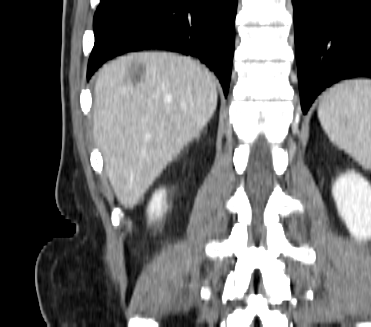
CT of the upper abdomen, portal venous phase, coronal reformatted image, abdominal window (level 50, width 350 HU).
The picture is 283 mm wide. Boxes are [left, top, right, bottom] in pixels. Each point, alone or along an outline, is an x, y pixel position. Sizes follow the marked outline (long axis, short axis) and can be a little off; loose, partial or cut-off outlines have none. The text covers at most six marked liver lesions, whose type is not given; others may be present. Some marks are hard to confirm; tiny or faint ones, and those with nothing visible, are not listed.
Findings: This plane shows a hypoattenuating focal lesion in the right lobe, about 22 x 16 mm. It is hypoattenuating to the liver parenchyma by about 60 HU (65 versus 125 HU). It lies within [124, 59, 145, 86].
IMPRESSION: Hypoattenuating focal lesion, 2.2 cm, in the right lobe.